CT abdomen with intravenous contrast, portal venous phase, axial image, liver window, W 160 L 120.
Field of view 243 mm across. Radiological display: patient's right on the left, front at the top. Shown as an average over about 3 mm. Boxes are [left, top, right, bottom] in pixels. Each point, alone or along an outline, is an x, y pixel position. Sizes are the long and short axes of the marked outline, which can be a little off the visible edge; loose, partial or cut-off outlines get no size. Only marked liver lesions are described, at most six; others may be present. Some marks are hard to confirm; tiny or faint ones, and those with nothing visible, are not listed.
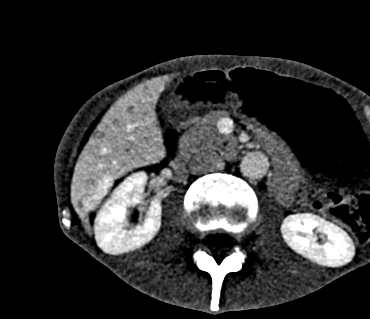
Description: There is a lobulated hyperattenuating lesion in the right hepatic lobe. It is larger on the slices above. Its attenuation is about 165 HU; the adjacent liver is about 140 HU. Its outline is notched, as when neighboring lesions touch. Location on the image: (91, 202).
Impression: Lobulated hyperattenuating lesion in the right hepatic lobe on this slice.